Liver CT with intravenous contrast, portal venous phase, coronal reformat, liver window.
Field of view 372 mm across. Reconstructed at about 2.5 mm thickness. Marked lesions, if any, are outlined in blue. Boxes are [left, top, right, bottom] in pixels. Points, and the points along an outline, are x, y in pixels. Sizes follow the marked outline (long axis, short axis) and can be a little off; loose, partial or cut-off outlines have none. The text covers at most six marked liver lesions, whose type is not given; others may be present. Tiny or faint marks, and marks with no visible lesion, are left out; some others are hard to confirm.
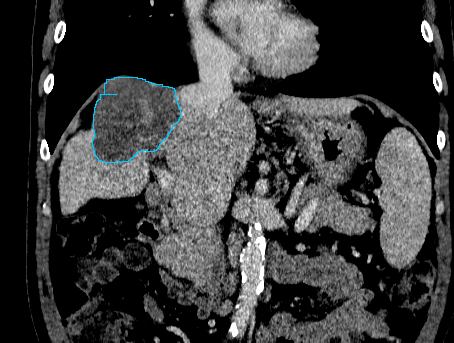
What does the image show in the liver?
This plane shows a poorly enhancing, hypoattenuating lesion in the right lobe, subcapsular, about 83 by 66 mm.
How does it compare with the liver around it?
Its attenuation is about 50 HU; the adjacent liver is about 100 HU.